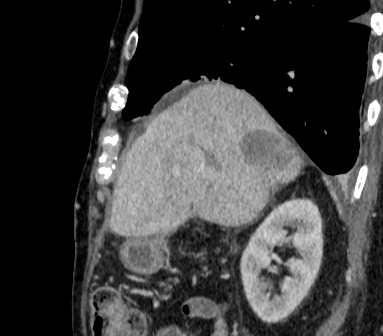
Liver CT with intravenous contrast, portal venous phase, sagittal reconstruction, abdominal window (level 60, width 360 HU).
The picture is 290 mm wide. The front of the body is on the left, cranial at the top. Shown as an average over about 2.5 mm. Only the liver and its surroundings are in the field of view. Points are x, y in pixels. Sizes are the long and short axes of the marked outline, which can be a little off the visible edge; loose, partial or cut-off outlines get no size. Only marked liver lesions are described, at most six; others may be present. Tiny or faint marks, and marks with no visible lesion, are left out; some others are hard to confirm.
- Findings: This plane shows two marked liver lesions. (1) 40 x 28 mm oval poorly enhancing, hypoattenuating lesion in the right hepatic lobe, toward the back, at (263, 148). (2) Hypoattenuating lesion, in the right hepatic lobe, at (191, 139).
- Appearance: Lesion 1's attenuation is about 55 HU; the adjacent liver is about 100 HU.
- Impression: Two liver lesions in the right lobe, the largest 4.0 cm on this plane.